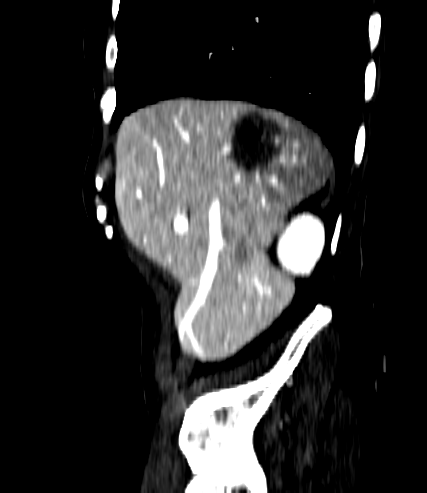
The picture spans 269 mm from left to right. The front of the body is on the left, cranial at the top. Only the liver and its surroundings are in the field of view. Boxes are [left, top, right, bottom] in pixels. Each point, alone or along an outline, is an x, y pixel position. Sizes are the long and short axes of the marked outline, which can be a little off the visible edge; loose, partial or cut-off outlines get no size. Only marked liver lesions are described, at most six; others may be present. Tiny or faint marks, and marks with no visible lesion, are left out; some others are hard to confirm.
CT abdomen, sagittal reconstruction, narrow liver window (level 120, width 150 HU).
FINDINGS: This plane shows two marked liver lesions. (1) Rounded hypoattenuating mass, 39 by 33 mm, in the right lobe, outline 244,111 260,111 264,119 274,119 274,122 280,127 281,146 279,154 277,158 272,159 269,166 264,166 263,170 242,170 241,166 235,166 231,158 234,123 236,119 241,118. (2) Hypoattenuating lesion, in the right liver lobe, at (244, 253). Lesion 1 measures about 50 HU against about 125 HU in the liver around it.
Summary: Two liver lesions in the right lobe, the largest 3.9 cm on this plane.